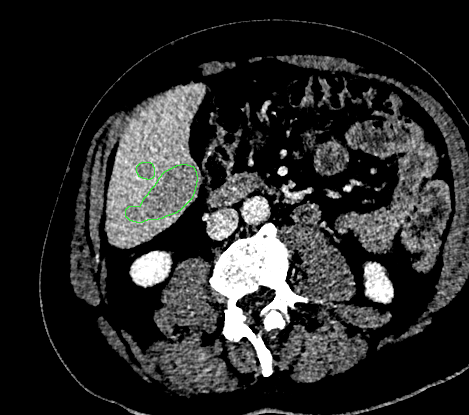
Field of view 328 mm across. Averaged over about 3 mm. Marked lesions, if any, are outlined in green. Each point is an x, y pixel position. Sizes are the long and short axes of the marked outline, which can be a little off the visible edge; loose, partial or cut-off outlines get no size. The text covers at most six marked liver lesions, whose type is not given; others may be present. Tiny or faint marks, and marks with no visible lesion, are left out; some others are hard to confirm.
Portal venous liver CT, axial slice, narrow liver window (level 80, width 160 HU).
Two focal liver lesions are marked on this slice. (1) 58 by 26 mm hypoattenuating lesion in the liver, at (175, 188). (2) Hypoattenuating focal lesion, 13 by 11 mm, in the right hepatic lobe, at (145, 170). Lesion 1's attenuation is about 80 HU; the adjacent liver is about 105 HU.